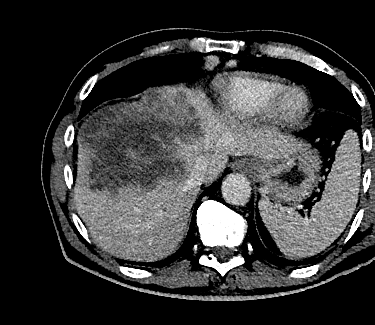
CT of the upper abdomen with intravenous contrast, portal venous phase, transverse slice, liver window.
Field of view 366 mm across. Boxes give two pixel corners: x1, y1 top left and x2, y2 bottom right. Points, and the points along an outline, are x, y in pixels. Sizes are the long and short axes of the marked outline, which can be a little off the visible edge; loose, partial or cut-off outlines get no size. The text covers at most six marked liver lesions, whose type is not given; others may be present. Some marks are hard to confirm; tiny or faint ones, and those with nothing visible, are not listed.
- Findings: There is a large hypoattenuating, poorly enhancing mass mainly in the right lobe.
- Appearance: It is hypoattenuating to the liver parenchyma by about 45 HU (45 versus 90 HU).
- Position: (132, 146).
- Impression: Large hypoattenuating, poorly enhancing mass mainly in the right lobe on this slice.